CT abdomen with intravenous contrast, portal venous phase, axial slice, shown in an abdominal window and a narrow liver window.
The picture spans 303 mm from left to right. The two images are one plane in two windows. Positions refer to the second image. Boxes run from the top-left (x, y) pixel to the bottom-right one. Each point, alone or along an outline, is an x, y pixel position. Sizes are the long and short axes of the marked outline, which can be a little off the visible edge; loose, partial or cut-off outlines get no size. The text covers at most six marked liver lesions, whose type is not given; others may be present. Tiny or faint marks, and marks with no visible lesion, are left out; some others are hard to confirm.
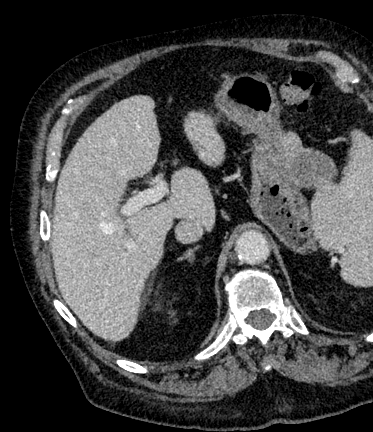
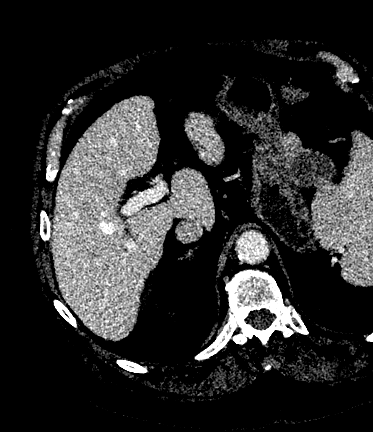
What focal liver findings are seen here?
A poorly enhancing, hypoattenuating mass lesion is seen in the left lobe, subcapsular; it measures about 37 x 29 mm on this slice.
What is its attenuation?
It is hypoattenuating to the liver parenchyma by about 65 HU (55 versus 120 HU).
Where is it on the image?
Location on the image: (288, 151) to (331, 186).